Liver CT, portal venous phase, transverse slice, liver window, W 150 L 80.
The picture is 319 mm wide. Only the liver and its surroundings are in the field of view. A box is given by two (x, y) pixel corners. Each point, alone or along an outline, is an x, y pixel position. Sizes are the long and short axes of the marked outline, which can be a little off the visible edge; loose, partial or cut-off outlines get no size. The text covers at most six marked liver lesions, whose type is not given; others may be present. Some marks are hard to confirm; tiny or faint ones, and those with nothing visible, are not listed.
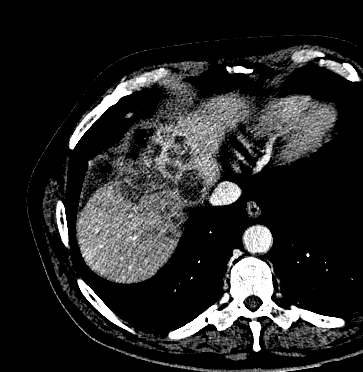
On this image: At least two marked liver lesions are seen on this slice. (1) Large lobulated hypoattenuating mass lesion mainly in the right lobe, at (133, 175). (2) 6 mm hypoattenuating lesion in the right hepatic lobe, outline (167, 232) (170, 232) (171, 236) (167, 236) (166, 235). At this size, lesion 2 is too small to characterize. Lesion 1's attenuation is about 45 HU; the adjacent liver is about 85 HU. It is partially enhancing, ranging from about 0 to 80 HU. Its outline is notched, as when neighboring lesions touch.
IMPRESSION: Multiple liver lesions in the right lobe.